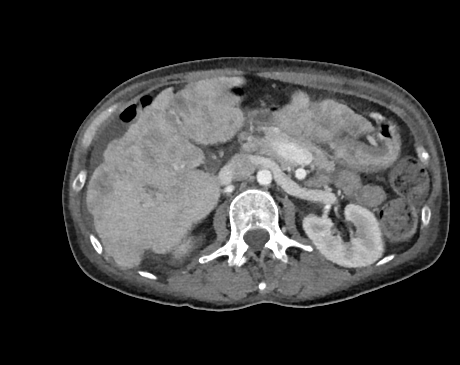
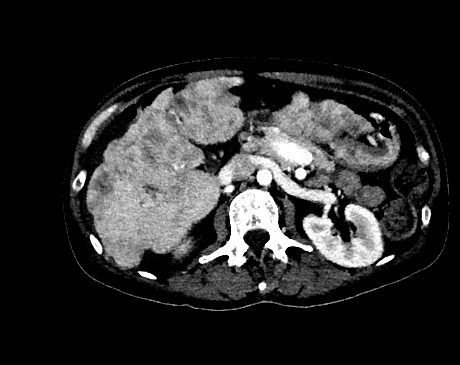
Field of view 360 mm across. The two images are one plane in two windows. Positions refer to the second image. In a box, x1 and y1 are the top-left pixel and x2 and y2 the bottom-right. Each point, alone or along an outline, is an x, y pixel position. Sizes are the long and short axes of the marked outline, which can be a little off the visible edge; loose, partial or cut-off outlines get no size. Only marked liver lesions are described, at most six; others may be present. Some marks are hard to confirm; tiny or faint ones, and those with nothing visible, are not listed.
CT of the liver, transverse slice, soft-tissue window, then liver window.
This slice shows at least four marked areas, which belong to at least two liver lesions. (1a) Slightly hypoattenuating part, mainly in the right lobe, at (154, 149). (2) Lobulated hypoattenuating lesion in the left hepatic lobe, at (324, 119). It is larger on the slices above. (1b) Hypoattenuating part, 30 by 17 mm overall, in the right liver lobe, within x1=92 y1=171 x2=113 y2=208. (1c) Mildly hypoattenuating part in the right liver lobe, at (182, 179). Part 1a measures about 85 HU against about 100 HU in the liver around it. It could be a cluster of lesions or two adjacent lesions that have merged.